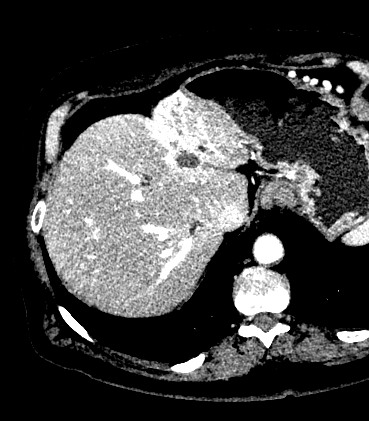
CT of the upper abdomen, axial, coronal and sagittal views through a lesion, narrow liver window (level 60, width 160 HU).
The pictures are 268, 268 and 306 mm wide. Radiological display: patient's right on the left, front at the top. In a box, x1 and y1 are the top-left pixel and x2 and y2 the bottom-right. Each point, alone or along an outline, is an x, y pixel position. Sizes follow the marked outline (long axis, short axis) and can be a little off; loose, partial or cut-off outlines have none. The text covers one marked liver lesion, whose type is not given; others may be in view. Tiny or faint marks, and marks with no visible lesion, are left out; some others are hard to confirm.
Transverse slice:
There is a hypoattenuating lesion in the liver, measuring about 16 x 11 mm. Its margin is well defined. Its edge follows 182,152 194,155 197,158 197,164 195,166 179,165 177,158.
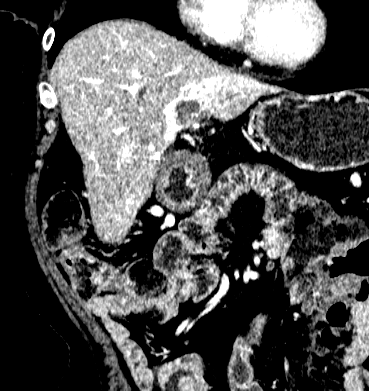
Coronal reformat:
17 x 14 mm. Its outline runs through 182,100 193,100 197,103 196,112 194,112 188,119 181,119 177,110 178,103.
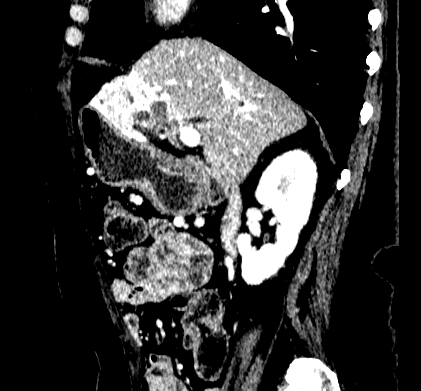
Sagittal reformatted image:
15 x 11 mm. Its edge follows 158,100 162,100 166,106 166,116 164,119 156,119 153,116 152,105.
Conclusion: The lesion spans 15 mm transverse, 11 mm anteroposterior and 14 mm craniocaudal, volume about 1.3 mL.